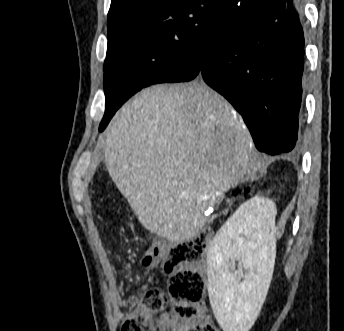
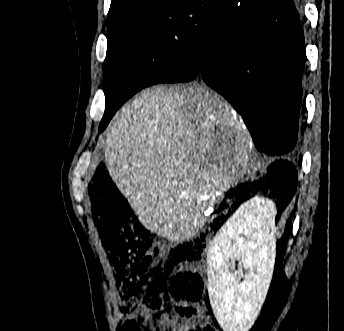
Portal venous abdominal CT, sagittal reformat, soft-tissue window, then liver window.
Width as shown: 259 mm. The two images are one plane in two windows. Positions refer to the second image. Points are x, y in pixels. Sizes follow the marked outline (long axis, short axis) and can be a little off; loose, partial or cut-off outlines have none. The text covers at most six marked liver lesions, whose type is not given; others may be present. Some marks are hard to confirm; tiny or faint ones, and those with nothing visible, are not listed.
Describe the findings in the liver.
Faintly hypoattenuating mass lesion in the right lobe, posteriorly.
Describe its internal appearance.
It measures about 65 HU against about 80 HU in the liver around it.
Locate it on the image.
Position: (223, 154).